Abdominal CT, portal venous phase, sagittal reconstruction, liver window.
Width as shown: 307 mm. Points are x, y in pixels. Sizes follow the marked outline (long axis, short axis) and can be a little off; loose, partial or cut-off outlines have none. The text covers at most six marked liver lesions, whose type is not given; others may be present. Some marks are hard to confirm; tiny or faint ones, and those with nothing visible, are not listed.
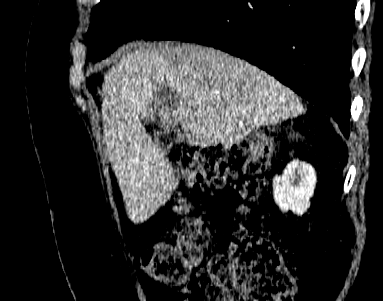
An oval poorly enhancing, hypoattenuating mass is seen in the right hepatic lobe; it measures about 3.5 x 2.6 cm on this plane. It measures about 60 HU against about 100 HU in the liver around it.